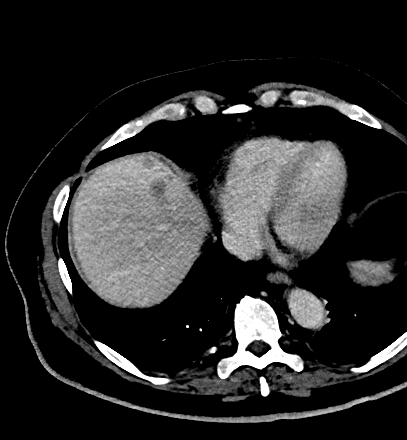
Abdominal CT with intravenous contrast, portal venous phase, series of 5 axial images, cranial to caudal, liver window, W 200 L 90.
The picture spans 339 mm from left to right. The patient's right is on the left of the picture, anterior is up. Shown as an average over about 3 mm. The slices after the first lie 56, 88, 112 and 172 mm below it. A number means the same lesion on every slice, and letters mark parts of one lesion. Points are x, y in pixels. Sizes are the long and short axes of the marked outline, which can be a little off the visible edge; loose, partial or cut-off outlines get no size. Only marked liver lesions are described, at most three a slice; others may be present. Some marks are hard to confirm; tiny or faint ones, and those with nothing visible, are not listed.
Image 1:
One marked liver lesion appears as two separate parts on this slice. (1a) Hypoattenuating part mainly in the right lobe, at (158, 189). This slice passes near its upper end. (1b) Hypoattenuating part, in the liver, at (148, 162). It is larger on the slices below. Part 1a measures about 75 HU against about 110 HU in the liver around it.
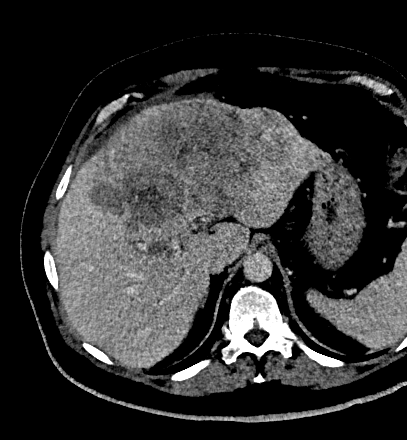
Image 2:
(1) There is a large hypoattenuating lesion in the liver. Its attenuation is about 70 HU; the adjacent liver is about 95 HU. It lies at (182, 159).
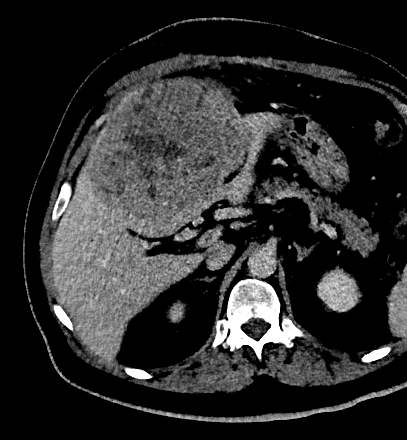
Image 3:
(1) This slice shows a hypoattenuating lesion in the liver, about 13.3 x 10.3 cm. Its attenuation is about 65 HU; the adjacent liver is about 90 HU.
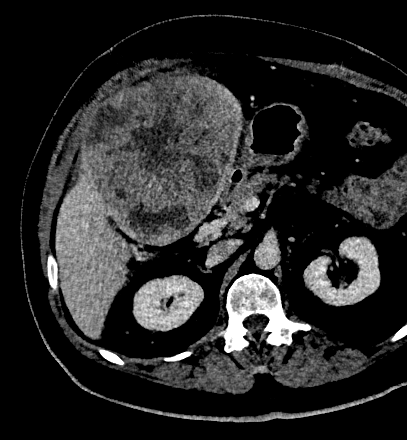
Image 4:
(1) Rounded hypoattenuating lesion in the liver, subcapsular, about 14.8 x 12.8 cm. It is hypoattenuating to the liver parenchyma by about 40 HU (60 versus 100 HU). It enhances only in part, measuring from about 20 to 90 HU.
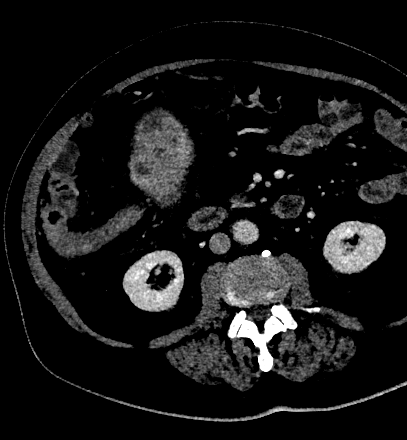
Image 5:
(1) There is a large mass in the liver. This slice passes near its lower end. It enhances only in part, measuring from about 25 to 90 HU. It lies at (161, 155).
Impression: Marked liver lesions in both lobes; areas that are separate on one slice join above or below it.